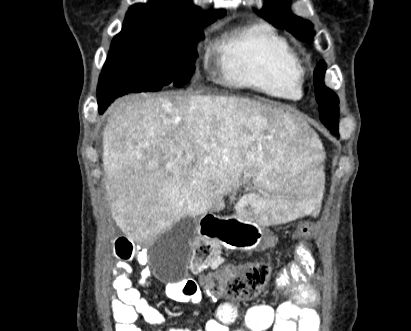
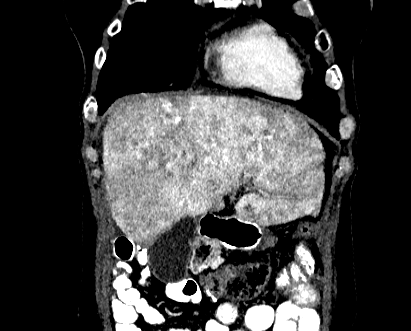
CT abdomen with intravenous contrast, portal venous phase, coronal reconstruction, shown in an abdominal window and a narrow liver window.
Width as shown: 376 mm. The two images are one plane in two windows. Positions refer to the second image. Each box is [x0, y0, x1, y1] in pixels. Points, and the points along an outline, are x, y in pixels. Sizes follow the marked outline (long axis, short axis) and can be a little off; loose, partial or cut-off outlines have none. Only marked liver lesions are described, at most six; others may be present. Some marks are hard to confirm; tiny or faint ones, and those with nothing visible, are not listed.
{"findings": "There are at least four marked areas on this plane; they are parts of at least three liver lesions. (1a) Faintly hypoattenuating part, in the left hepatic lobe, at (289, 195). (2) Hypoattenuating lesion, 1.5 x 1.0 cm, in the left hepatic lobe, within [244, 203, 256, 218]. (1b) Hypoattenuating part, in the left hepatic lobe, at (249, 169). (3) Hypoattenuating lesion in the left lobe, at (311, 167).", "appearance": "Part 1a measures about 105 HU against about 120 HU in the liver around it. Its outline is notched, as when neighboring lesions touch.", "impression": "Multiple liver lesions in the left lobe. All are hypoattenuating to the liver."}